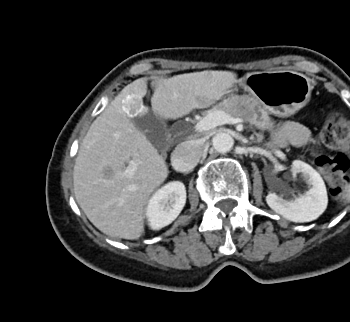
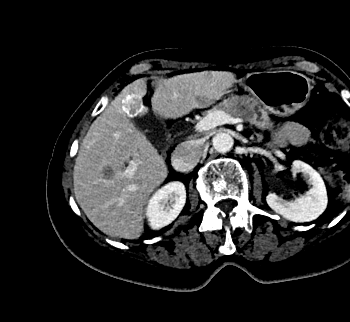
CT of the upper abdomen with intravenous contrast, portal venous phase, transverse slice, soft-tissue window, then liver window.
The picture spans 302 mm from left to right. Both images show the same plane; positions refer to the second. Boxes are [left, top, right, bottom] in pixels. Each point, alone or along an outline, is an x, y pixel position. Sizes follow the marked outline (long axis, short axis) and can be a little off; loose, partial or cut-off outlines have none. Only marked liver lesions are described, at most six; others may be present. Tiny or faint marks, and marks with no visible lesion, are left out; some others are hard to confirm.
Findings: This slice shows two marked liver lesions. (1) Nearly isoattenuating lesion in the right lobe, anteriorly, at (132, 104). (2) Rounded hypoattenuating focal lesion, 1.2 x 1.1 cm, in the right hepatic lobe, within [102, 166, 114, 178].
Impression: Two liver lesions in the right lobe on this slice.